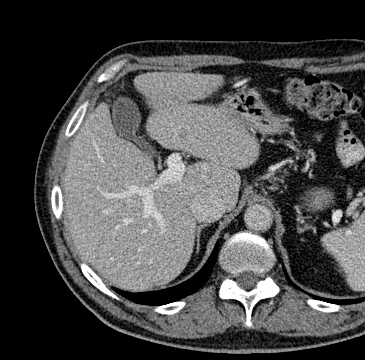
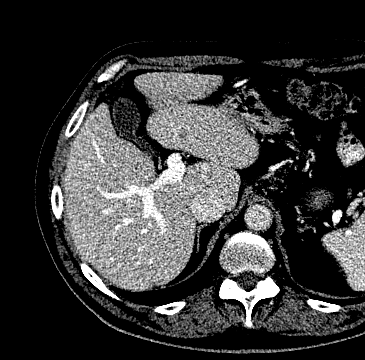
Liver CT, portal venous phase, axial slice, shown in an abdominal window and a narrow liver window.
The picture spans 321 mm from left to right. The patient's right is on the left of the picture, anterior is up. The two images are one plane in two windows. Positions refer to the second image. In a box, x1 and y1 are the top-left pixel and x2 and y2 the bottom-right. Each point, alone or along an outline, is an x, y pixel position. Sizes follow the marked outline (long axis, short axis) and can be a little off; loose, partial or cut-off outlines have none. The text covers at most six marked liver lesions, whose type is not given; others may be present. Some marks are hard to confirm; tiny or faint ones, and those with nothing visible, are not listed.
A hypoattenuating lesion is seen in the liver; it measures about 0.6 cm on this slice. At this size it is too small to characterize. Location on the image: x1=179 y1=133 x2=185 y2=137.